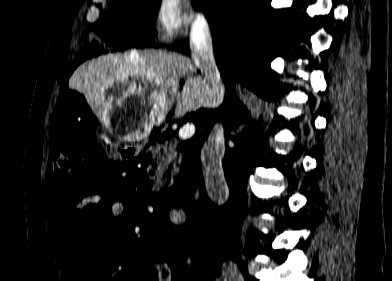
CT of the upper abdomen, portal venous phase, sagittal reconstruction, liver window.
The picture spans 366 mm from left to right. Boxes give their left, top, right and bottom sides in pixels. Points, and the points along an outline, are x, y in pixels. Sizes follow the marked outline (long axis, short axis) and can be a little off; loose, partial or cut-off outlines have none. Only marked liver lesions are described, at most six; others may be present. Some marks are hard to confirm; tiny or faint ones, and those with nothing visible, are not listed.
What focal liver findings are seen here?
This plane shows a large hypoattenuating mass in the left lobe.
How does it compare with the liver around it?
Its attenuation is about 75 HU; the adjacent liver is about 120 HU. It enhances unevenly, from about 40 to 140 HU. It may consist of adjoining lesions.
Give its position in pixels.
Location on the image: (130, 94).